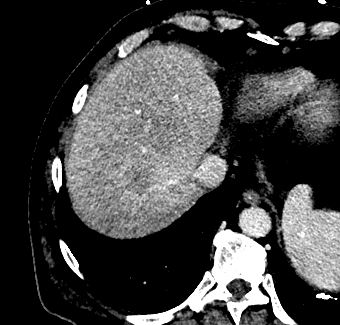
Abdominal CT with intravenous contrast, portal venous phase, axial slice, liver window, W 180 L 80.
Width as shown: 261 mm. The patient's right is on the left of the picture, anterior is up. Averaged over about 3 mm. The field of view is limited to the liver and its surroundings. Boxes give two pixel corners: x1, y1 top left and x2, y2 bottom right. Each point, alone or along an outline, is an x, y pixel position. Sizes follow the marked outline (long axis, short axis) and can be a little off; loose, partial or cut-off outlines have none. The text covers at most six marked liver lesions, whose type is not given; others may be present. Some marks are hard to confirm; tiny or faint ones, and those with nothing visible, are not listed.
Findings: This slice shows a hypoattenuating focal lesion in the right hepatic lobe, about 2.0 x 1.8 cm. It is hypoattenuating to the liver parenchyma by about 25 HU (80 versus 105 HU). Its edge follows 134,168 145,168 148,170 149,183 146,188 138,190 129,186 129,172.
Conclusion: Hypoattenuating focal lesion in the right hepatic lobe, up to 2.0 cm here.